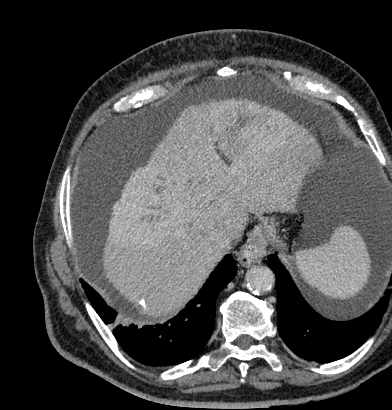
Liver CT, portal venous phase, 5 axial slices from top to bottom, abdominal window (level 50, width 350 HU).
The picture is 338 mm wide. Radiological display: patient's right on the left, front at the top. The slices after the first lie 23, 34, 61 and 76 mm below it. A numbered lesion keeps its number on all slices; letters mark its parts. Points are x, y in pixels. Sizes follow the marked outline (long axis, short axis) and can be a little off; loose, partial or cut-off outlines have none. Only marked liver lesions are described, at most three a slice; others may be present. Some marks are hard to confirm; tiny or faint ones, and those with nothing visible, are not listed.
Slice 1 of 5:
This slice shows three marked liver lesions. (1) Slightly hypoattenuating lesion in the left hepatic lobe, at (232, 129). (2) Markedly hyperattenuating focal lesion, 6 mm, in the right liver lobe, posteriorly, at (142, 302). (3) Hypoattenuating lesion in the right lobe, at (150, 218). It is larger on the slices below. At this size, lesion 2 is too small to characterize. Lesion 1 is hypoattenuating to the liver parenchyma by about 15 HU (75 versus 90 HU).
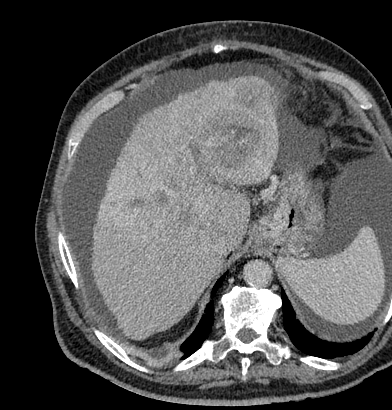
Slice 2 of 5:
Three marked liver lesions are seen on this slice. (1) Large hypoattenuating mass lesion, in the left hepatic lobe, at (232, 139). (4) Lesion in the liver, at (182, 220). (5) Hypoattenuating lesion in the right hepatic lobe, at (160, 201). Lesion 1 measures about 65 HU against about 85 HU in the liver around it.
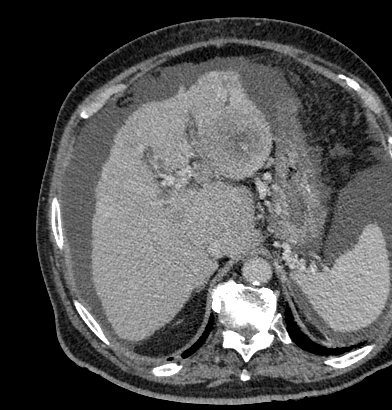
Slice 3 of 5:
Two focal liver lesions are marked on this slice. (1) 53 by 50 mm rounded hypoattenuating lesion in the left liver lobe, at (231, 138). (4) Rounded hypoattenuating focal lesion, 12 by 11 mm, in the liver, at (177, 217). Lesion 1 measures about 60 HU against about 80 HU in the liver around it.
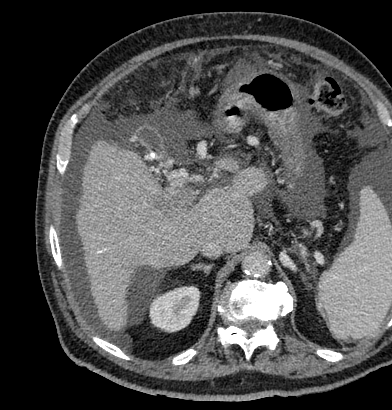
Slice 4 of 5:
(4) This slice shows a hypoattenuating lesion in the right liver lobe. It is larger on the slices above. It is hypoattenuating to the liver parenchyma by about 25 HU (50 versus 75 HU). Position: (159, 203).
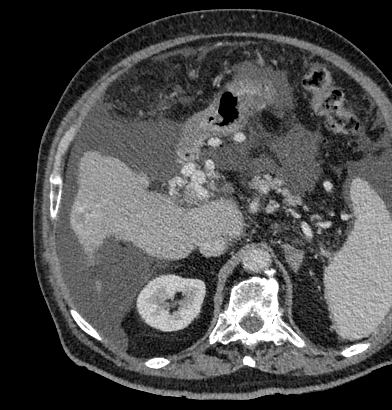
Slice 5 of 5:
(6) Round nearly isoattenuating lesion in the right lobe, about 25 by 24 mm. Its attenuation is about 90 HU; the adjacent liver is about 85 HU.
IMPRESSION: These slices show six marked liver lesions in both lobes.